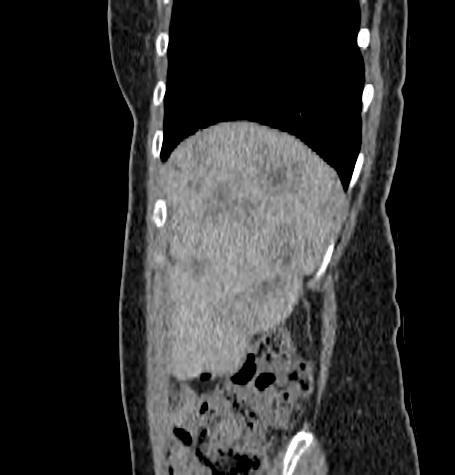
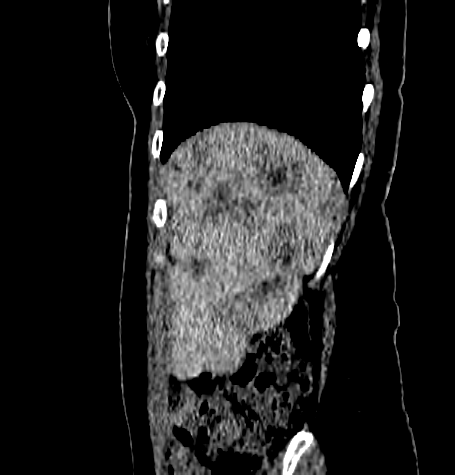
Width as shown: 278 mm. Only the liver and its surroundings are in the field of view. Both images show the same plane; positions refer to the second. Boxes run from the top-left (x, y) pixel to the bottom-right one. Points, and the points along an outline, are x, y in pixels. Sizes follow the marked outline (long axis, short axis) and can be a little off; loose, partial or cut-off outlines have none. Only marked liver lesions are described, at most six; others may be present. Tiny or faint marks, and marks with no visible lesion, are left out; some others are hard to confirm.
CT of the liver with intravenous contrast, portal venous phase, sagittal reformat, soft-tissue window, then liver window.
{"findings": "This plane shows four marked areas that join into one lesion outside it. (1a) Large hypoattenuating part, in the right liver lobe, at (286, 250). (1b) Large hypoattenuating part in the right liver lobe, at (220, 202). (1c) Hypoattenuating part, in the right liver lobe, at (278, 173). (1d) 1.8 x 1.4 cm poorly enhancing, hypoattenuating part in the right hepatic lobe, outline 196,252 203,252 203,255 207,256 211,265 207,271 204,271 203,274 200,275 200,278 191,278 191,275 188,274 187,271 187,262 192,256 196,255.", "appearance": "Part 1a measures about 65 HU against about 90 HU in the liver around it. It is partially enhancing, ranging from about 30 to 95 HU. Its outline is notched, as when neighboring lesions touch."}